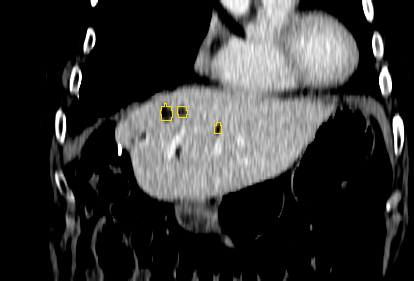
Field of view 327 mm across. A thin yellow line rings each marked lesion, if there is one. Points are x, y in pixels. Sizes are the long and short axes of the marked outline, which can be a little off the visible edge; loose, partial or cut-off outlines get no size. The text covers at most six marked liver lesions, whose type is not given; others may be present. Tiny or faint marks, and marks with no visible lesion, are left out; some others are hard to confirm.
CT of the liver, portal venous phase, coronal reformatted image, narrow liver window (level 80, width 150 HU).
Findings: Three focal liver lesions are marked on this plane. (1) 12 by 8 mm hypoattenuating focal lesion in the liver, at (166, 112). (2) 9 by 7 mm hypoattenuating focal lesion in the liver, at (182, 112). (3) Hypoattenuating lesion, 8 by 5 mm, in the liver, at (217, 128). Lesions 2 and 3 are too small to characterize. Lesion 1 is hypoattenuating to the liver parenchyma by about 85 HU (15 versus 100 HU). Its margin is well defined.
Impression: Three liver lesions, the largest 1.2 cm on this plane. All are hypoattenuating to the liver.